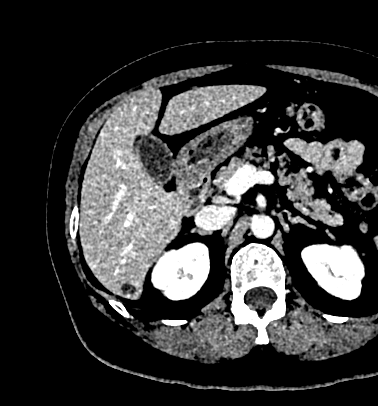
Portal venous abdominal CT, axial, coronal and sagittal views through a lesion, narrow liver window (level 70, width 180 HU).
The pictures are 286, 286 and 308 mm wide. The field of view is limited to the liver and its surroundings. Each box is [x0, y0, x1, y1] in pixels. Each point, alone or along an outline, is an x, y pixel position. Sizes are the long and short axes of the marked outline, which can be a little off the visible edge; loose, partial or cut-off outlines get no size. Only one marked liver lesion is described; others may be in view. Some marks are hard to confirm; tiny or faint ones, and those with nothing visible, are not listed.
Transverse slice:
Hypoattenuating focal lesion in the right liver lobe, posteriorly, about 12 x 9 mm. It measures about 10 HU against about 95 HU in the liver around it. It is well defined. Location on the image: [122, 283, 135, 294].
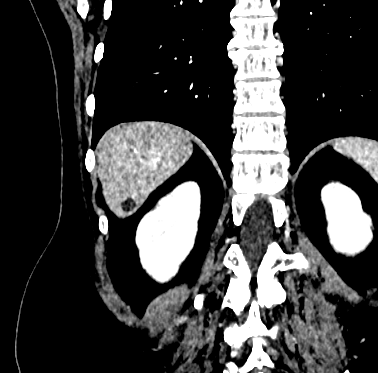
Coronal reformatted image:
11 x 10 mm. Location on the image: [121, 198, 135, 211].
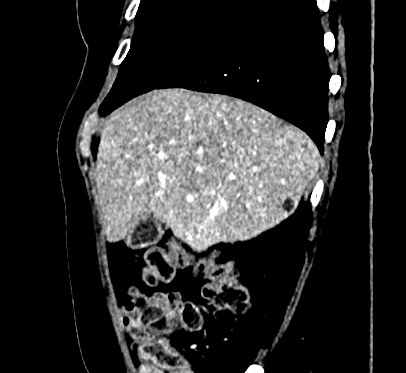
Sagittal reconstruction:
10 x 9 mm. Its bounding box is [283, 198, 294, 211].
Summary: The lesion has a longest axial diameter of 12 mm over all slices, spans 11 mm from top to bottom and holds about 0.55 mL.